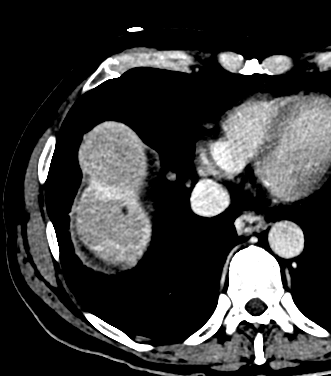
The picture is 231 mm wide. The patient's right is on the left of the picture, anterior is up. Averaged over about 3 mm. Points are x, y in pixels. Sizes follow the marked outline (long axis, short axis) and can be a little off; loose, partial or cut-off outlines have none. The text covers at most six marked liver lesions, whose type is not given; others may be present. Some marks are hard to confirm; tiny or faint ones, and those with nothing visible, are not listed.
CT of the upper abdomen, portal venous phase, axial image, narrow liver window (level 80, width 160 HU).
- Findings: One marked liver lesion appears as two separate parts on this slice. (1a) 60 by 45 mm nearly isoattenuating part in the right liver lobe, subcapsular, at (117, 234). (1b) Almost isoattenuating part in the right liver lobe, abutting the liver capsule, at (114, 159).
- Appearance: Part 1a's attenuation is about 95 HU; the adjacent liver is about 100 HU.